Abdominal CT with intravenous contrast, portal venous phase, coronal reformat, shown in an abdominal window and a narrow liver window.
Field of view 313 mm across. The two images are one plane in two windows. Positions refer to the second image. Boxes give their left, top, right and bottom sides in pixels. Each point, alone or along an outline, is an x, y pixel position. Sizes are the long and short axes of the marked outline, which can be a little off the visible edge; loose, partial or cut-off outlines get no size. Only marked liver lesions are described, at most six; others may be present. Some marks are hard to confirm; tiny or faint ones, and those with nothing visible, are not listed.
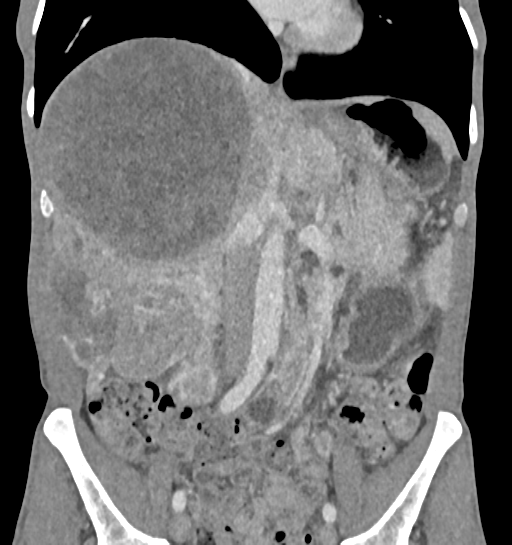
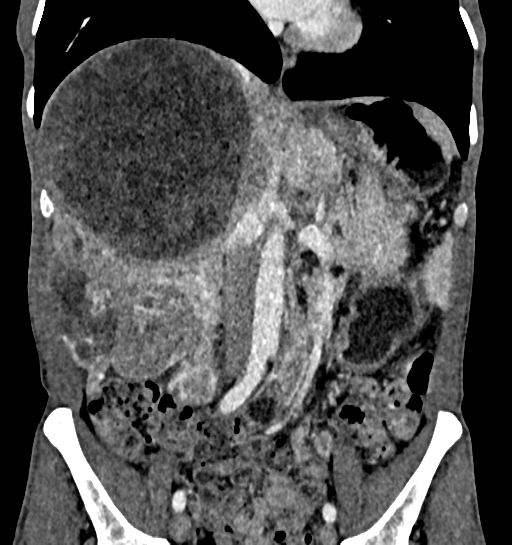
{"findings": "There are at least four marked areas on this plane; they are parts of at least three liver lesions. (1a) Large hypoattenuating, poorly enhancing part mostly in the right hepatic lobe, abutting the liver capsule, at (149, 140). (2) 95 by 59 mm hypoattenuating lesion in the right hepatic lobe, within left=47, top=267, right=196, bottom=377. (3) Lesion, in the liver, at (192, 393). This plane passes near its edge. (1b) Hypoattenuating part in the liver, at (262, 160).", "appearance": "Part 1a is hypoattenuating to the liver parenchyma by about 55 HU (40 versus 95 HU).", "impression": "Multiple liver lesions."}